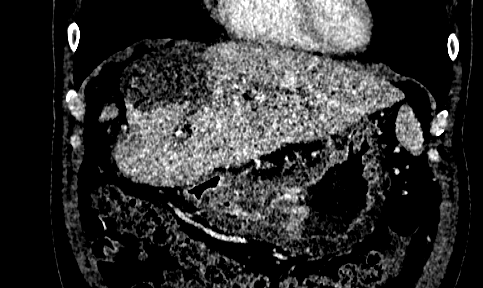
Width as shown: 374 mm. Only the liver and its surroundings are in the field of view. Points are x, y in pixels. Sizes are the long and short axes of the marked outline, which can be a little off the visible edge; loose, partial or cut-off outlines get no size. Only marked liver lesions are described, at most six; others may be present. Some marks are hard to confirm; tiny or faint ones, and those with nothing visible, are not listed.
Abdominal CT with intravenous contrast, portal venous phase, coronal reformatted image, narrow liver window (level 90, width 150 HU).
On this image: One marked liver lesion appears as at least three separate parts on this plane. (1a) Hypoattenuating, poorly enhancing part, 66 by 52 mm, in the liver, subcapsular, at (174, 75). (1b) Hypoattenuating part, in the right liver lobe, abutting the liver capsule, at (109, 110). (1c) Hypoattenuating part in the liver, at (191, 111). Part 1a's attenuation is about 35 HU; the adjacent liver is about 95 HU.